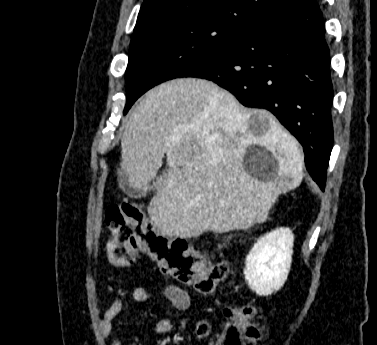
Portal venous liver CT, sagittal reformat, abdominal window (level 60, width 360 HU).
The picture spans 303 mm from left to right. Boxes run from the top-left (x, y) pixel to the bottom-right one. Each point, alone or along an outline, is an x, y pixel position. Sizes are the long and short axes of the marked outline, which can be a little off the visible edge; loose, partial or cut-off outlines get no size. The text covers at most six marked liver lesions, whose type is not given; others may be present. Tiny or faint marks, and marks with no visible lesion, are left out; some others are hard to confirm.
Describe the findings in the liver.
This plane shows four marked liver lesions. (1) Lobulated hypoattenuating lesion in the right liver lobe, toward the back, 4.8 x 2.6 cm overall, outline 252,143 254,143 255,145 263,146 269,149 274,154 278,163 278,176 279,177 289,176 292,179 291,186 281,187 276,180 270,181 258,180 257,178 252,177 245,170 243,166 243,159 246,148. (2) Hypoattenuating focal lesion, 2.7 x 2.1 cm, in the right liver lobe, outline 188,133 193,133 199,140 204,143 205,146 204,151 194,161 178,162 176,160 176,149 182,138. (3) 2.1 x 1.9 cm hypoattenuating lesion in the right lobe, toward the back, outline 255,112 264,113 268,117 269,122 268,130 262,136 259,137 252,136 248,134 246,131 246,123 248,118 252,113. (4) Hypoattenuating lesion, in the right lobe, at (230, 142).
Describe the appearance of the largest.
Lesion 1's attenuation is about 25 HU; the adjacent liver is about 120 HU. It enhances only in part, measuring from about 0 to 85 HU. It could be a cluster of lesions or two adjacent lesions that have merged. Its margin is well defined.